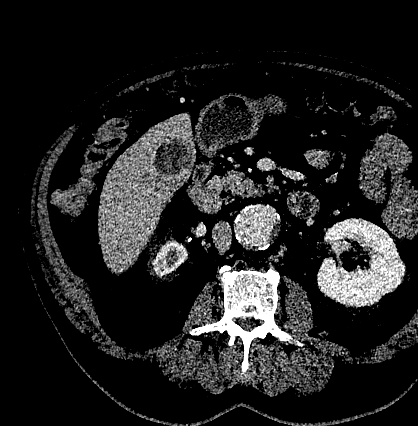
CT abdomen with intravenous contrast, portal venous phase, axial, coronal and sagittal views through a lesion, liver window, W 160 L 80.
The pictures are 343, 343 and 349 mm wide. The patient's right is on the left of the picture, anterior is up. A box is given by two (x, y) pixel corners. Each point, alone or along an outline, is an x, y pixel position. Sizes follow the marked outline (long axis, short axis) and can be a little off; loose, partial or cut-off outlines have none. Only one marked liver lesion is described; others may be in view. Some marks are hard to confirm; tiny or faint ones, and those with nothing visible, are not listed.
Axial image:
Round poorly enhancing, hypoattenuating mass lesion in the liver, about 33 by 29 mm. Its attenuation is about 35 HU; the adjacent liver is about 80 HU. Its edge follows (173, 139) (181, 140) (188, 145) (192, 152) (192, 160) (187, 168) (176, 174) (166, 175) (157, 170) (155, 166) (155, 156) (158, 147) (162, 143) (168, 142).
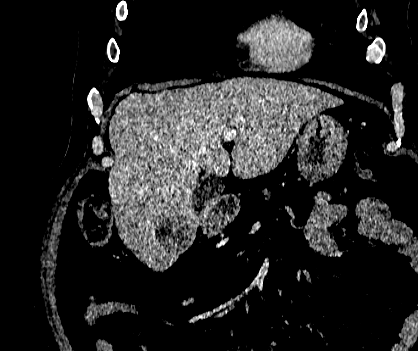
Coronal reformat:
31 by 29 mm. Its edge follows (169, 217) (179, 217) (183, 219) (185, 222) (189, 224) (192, 229) (192, 238) (190, 242) (182, 249) (175, 251) (168, 250) (160, 245) (156, 239) (155, 235) (156, 228) (163, 219).
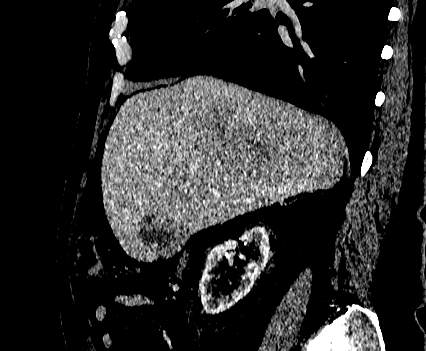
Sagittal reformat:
35 by 28 mm. Its edge follows (148, 215) (165, 219) (170, 224) (170, 226) (173, 229) (174, 235) (174, 242) (170, 249) (152, 250) (142, 243) (139, 235) (140, 222) (143, 217).
Conclusion: The lesion is 3.1 x 3.0 x 3.1 cm in extent (transverse x anteroposterior x craniocaudal), about 14 mL.